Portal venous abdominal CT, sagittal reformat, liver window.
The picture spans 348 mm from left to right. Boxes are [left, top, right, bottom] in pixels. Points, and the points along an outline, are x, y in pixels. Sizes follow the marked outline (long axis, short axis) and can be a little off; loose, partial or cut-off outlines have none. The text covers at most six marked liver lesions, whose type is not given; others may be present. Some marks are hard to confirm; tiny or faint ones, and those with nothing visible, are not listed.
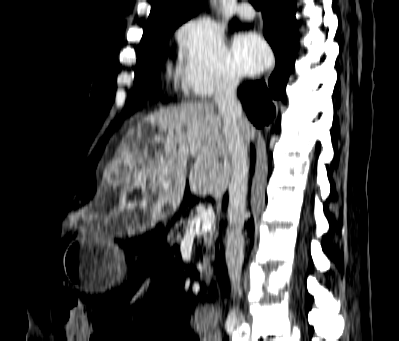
{"findings": "Four focal liver lesions are marked on this plane. (1) Large hypoattenuating mass in the left lobe, abutting the liver capsule, at (142, 143). (2) 1.2 x 1.1 cm rounded hypoattenuating, poorly enhancing lesion in the left liver lobe, outline 163,203 171,203 171,205 173,206 172,214 163,214 162,211. (3) 0.6 x 0.4 cm hypoattenuating focal lesion in the left hepatic lobe, outline 183,126 186,126 187,131 184,131. (4) Hypoattenuating lesion in the liver, at (220, 157). At this size, lesion 3 is too small to characterize.", "appearance": "Lesion 1 is hypoattenuating to the liver parenchyma by about 35 HU (45 versus 80 HU). It enhances only in part, measuring from about 20 to 80 HU. It may consist of adjoining lesions.", "impression": "Multiple liver lesions. All are hypoattenuating to the liver."}